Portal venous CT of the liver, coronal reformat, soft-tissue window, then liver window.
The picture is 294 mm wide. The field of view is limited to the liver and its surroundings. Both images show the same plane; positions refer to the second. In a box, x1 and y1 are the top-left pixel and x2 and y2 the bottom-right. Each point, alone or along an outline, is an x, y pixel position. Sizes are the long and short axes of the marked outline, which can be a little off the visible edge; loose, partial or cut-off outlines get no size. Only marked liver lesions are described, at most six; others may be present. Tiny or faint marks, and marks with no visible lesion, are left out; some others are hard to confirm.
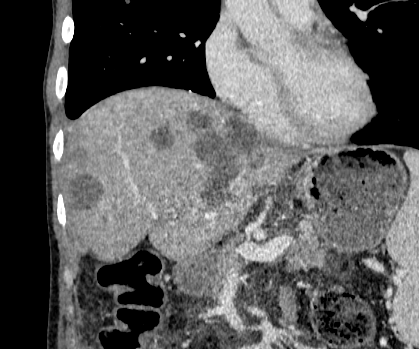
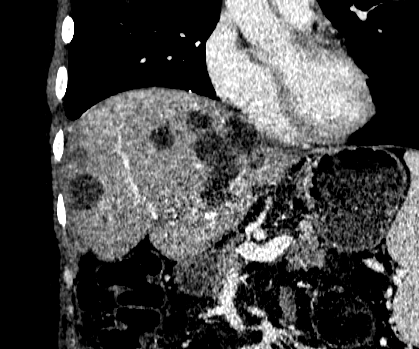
Findings: Four focal liver lesions are marked on this plane. (1) Hypoattenuating lesion, 70 by 48 mm overall, in the liver, outline 197,110 208,114 213,126 218,130 223,129 229,117 242,118 255,128 262,140 265,159 257,166 249,160 242,161 241,170 231,185 231,196 219,206 211,206 201,197 209,168 196,156 195,135 188,123 188,114. (2) 29 by 26 mm rounded hypoattenuating, poorly enhancing focal lesion in the right hepatic lobe, outline 80,173 91,175 101,185 102,193 98,202 90,209 85,210 84,212 73,212 72,210 68,209 70,204 66,196 68,192 66,187 71,178 74,175. (3) 18 by 16 mm hypoattenuating lesion in the right lobe, outline 157,127 166,127 170,131 173,140 169,149 158,150 151,142 151,131. (4) Hypoattenuating focal lesion, in the right liver lobe, at (79, 153). This plane passes near its edge. Lesion 1's attenuation is about 35 HU; the adjacent liver is about 95 HU. It is partially enhancing, ranging from about 5 to 75 HU. It may consist of adjoining lesions.
IMPRESSION: Multiple liver lesions, up to 7.0 cm here. All are hypoattenuating to the liver.